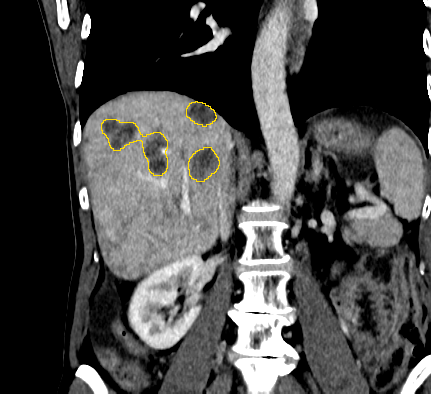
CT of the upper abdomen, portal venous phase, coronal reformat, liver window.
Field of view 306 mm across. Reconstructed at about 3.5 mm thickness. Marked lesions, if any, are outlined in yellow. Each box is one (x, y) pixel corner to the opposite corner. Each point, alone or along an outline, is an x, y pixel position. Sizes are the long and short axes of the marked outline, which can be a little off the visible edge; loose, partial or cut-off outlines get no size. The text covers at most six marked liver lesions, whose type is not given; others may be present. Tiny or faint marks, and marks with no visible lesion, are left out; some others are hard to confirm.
On this image: There are three marked areas on this plane; they are parts of two liver lesions. (1) Hypoattenuating, poorly enhancing lesion in the right liver lobe, 5.6 x 2.3 cm overall, at (119, 134). (2a) Poorly enhancing, hypoattenuating part, 2.5 x 2.0 cm, in the liver, at (203, 163). (2b) Oval hypoattenuating, poorly enhancing part, 2.1 x 1.4 cm, in the liver, at (198, 112). Lesion 1's attenuation is about 55 HU; the adjacent liver is about 95 HU. It may consist of adjoining lesions.
Impression: Multiple liver lesions, up to 5.6 cm here. All are hypoattenuating to the liver.